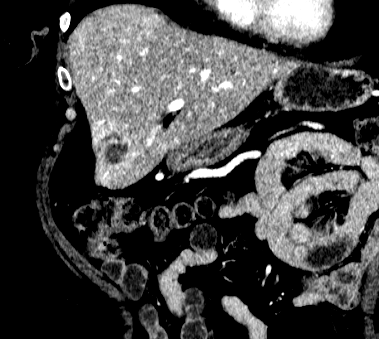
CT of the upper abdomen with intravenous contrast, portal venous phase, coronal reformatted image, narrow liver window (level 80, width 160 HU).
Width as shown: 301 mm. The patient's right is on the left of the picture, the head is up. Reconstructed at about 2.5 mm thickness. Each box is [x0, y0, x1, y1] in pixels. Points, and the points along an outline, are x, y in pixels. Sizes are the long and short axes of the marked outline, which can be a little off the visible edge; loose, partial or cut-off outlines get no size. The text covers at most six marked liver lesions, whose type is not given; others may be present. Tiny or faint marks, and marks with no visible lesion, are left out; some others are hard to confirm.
- Findings: This plane shows a round hypoattenuating lesion in the right lobe, about 24 x 22 mm.
- Appearance: Its attenuation is about 55 HU; the adjacent liver is about 115 HU. It is partially enhancing, ranging from about 35 to 110 HU.
- Position: Its bounding box is [99, 134, 127, 163].
- Impression: Round hypoattenuating lesion in the right lobe, up to 2.4 cm here.